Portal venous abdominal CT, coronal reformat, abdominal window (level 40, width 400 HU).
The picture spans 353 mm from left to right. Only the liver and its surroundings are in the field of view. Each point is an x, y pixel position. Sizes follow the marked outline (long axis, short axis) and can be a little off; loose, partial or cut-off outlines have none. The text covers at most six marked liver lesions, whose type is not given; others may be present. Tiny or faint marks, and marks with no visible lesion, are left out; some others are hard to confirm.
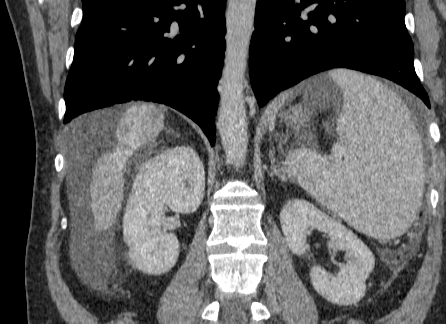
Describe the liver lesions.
A lesion is seen in the right liver lobe.
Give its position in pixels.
Position: (138, 127).